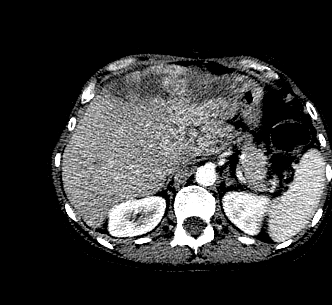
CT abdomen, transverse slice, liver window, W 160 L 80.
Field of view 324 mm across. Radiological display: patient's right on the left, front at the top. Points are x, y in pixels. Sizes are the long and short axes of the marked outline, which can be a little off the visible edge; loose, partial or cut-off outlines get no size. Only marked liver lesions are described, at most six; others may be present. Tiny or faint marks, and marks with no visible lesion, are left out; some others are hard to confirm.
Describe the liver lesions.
This slice shows at least two marked areas that join into one lesion outside it. (1a) Hypoattenuating part, 6.2 x 3.2 cm, in the liver, at (145, 88). (1b) Hypoattenuating part, 4.9 x 2.5 cm overall, in the left hepatic lobe, at (199, 90).
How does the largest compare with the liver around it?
Part 1a measures about 55 HU against about 80 HU in the liver around it.